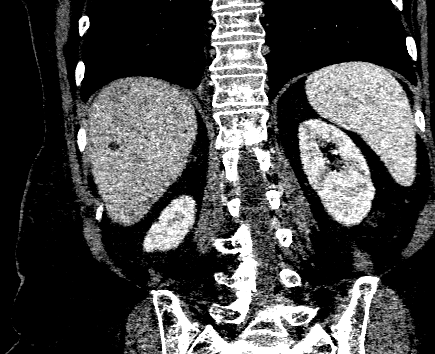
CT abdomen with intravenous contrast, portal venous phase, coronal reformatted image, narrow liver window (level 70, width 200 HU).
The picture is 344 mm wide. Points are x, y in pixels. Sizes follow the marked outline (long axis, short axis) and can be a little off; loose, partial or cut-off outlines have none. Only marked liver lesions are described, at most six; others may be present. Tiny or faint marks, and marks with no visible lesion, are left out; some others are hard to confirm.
This plane shows a hypoattenuating lesion in the right lobe, about 0.8 cm. At this size it is too small to characterize. It lies at (113, 146).